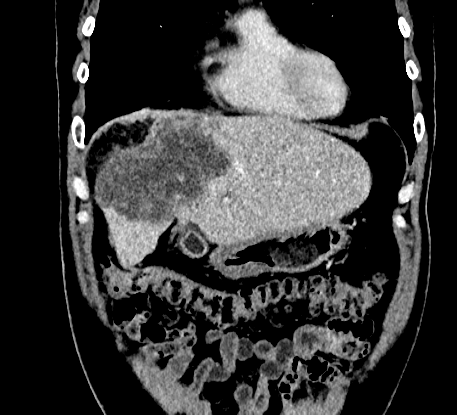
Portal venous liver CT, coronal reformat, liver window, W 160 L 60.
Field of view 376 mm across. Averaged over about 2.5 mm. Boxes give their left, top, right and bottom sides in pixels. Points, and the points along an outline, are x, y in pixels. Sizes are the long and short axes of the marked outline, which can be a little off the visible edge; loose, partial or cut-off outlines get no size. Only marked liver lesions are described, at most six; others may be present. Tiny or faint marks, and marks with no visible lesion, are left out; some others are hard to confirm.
On this image: Poorly enhancing, hypoattenuating lesion in the liver, about 120 x 68 mm. Its attenuation is about 40 HU; the adjacent liver is about 90 HU. Its edge follows (195, 114) (204, 120) (219, 120) (219, 128) (212, 130) (211, 134) (228, 157) (229, 163) (224, 173) (209, 179) (202, 194) (190, 202) (181, 203) (164, 224) (129, 219) (113, 208) (101, 205) (97, 198) (97, 187) (105, 165) (144, 146) (155, 135) (160, 120).
Summary: Poorly enhancing, hypoattenuating lesion in the liver, up to 12.0 cm here.